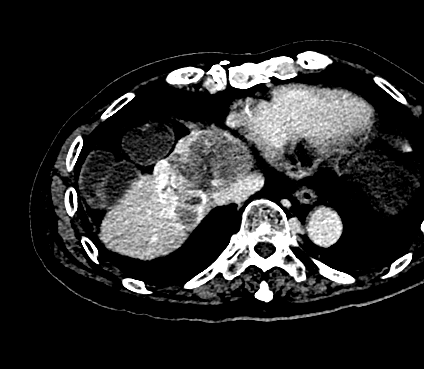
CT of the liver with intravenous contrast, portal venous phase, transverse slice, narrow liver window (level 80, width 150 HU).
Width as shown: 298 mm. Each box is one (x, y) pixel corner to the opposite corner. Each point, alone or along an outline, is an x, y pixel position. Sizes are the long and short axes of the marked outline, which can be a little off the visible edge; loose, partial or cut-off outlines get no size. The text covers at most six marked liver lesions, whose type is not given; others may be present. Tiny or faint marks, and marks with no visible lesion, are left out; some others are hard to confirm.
A lobulated hypoattenuating lesion is seen mainly in the right lobe; it measures about 7.2 x 5.5 cm overall on this slice. Its attenuation is about 75 HU; the adjacent liver is about 115 HU. It enhances unevenly, from about 40 to 140 HU. It could be a cluster of lesions or two adjacent lesions that have merged. Its bounding box is (155, 128) to (254, 225).